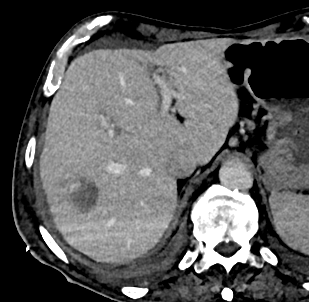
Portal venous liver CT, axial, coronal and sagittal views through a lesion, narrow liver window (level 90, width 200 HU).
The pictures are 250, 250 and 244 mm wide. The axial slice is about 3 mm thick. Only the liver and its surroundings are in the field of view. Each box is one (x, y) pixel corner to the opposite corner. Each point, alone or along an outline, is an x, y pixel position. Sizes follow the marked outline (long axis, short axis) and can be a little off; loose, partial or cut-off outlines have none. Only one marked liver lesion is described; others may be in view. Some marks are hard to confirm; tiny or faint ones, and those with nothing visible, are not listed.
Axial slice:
There is a hypoattenuating focal lesion in the right liver lobe, measuring about 27 by 24 mm. Its attenuation is about 65 HU; the adjacent liver is about 105 HU. It lies within (69, 178) to (98, 211).
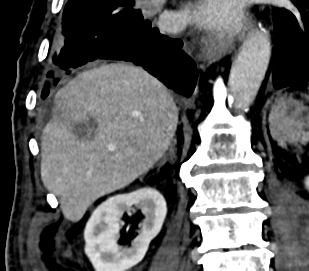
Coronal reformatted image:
Position: (84, 127).
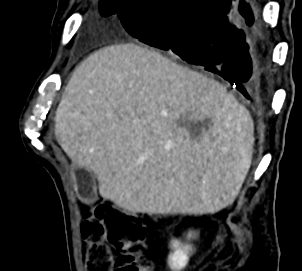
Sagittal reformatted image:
Location on the image: (196, 126).
Impression: Hypoattenuating focal lesion in the right liver lobe.